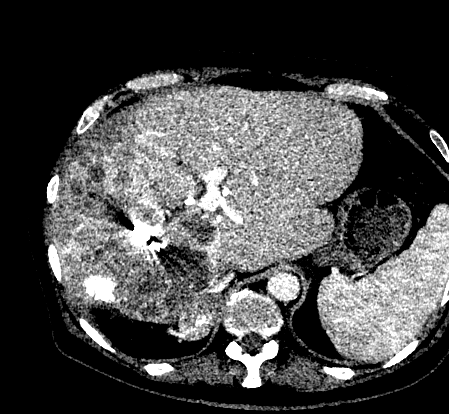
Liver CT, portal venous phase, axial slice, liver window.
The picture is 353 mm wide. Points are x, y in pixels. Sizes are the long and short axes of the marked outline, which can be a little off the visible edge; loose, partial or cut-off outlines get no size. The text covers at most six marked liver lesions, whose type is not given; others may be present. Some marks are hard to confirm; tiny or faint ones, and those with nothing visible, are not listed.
Large lobulated heterogeneous mass mainly in the right lobe. Its outline is notched, as when neighboring lesions touch. A markedly hyperattenuating focus of over 300 HU lies within it. Location on the image: (115, 241).